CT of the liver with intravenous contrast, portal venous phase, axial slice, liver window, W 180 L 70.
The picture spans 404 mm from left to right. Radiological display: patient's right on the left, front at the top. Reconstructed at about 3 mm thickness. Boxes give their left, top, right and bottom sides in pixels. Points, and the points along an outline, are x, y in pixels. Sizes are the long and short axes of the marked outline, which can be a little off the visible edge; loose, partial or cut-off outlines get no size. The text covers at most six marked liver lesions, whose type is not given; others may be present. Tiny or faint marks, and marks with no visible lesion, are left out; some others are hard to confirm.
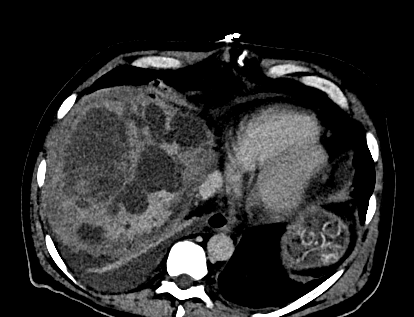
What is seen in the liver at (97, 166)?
Large hypoattenuating mass in the liver. This slice passes near its upper end. Its attenuation is about 25 HU; the adjacent liver is about 55 HU. It could be a cluster of lesions or two adjacent lesions that have merged.
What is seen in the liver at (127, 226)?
Hypoattenuating lesion in the right liver lobe, toward the back, about 5 mm. At this size it is too small to characterize.
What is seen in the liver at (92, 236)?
Ovoid hypoattenuating focal lesion in the right lobe, toward the back. It is larger on the slices below. Its attenuation is about 15 HU; the adjacent liver is about 55 HU.